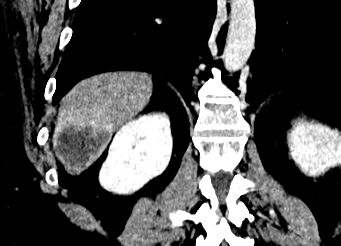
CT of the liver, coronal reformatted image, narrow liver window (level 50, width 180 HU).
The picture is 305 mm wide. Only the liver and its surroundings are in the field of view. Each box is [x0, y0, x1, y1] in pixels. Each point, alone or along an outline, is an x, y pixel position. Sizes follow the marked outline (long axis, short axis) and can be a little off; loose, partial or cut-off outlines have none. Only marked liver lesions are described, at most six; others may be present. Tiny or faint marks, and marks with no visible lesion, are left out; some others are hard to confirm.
There is a rounded hypoattenuating mass lesion in the right liver lobe, abutting the liver capsule, measuring about 48 by 42 mm. Its attenuation is about 25 HU; the adjacent liver is about 75 HU. Its outline runs through 69,125 77,127 87,126 90,127 93,131 105,132 108,136 107,141 96,156 84,168 77,171 71,171 67,168 57,150 58,135 65,126.